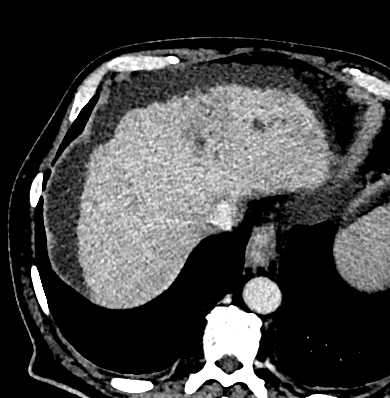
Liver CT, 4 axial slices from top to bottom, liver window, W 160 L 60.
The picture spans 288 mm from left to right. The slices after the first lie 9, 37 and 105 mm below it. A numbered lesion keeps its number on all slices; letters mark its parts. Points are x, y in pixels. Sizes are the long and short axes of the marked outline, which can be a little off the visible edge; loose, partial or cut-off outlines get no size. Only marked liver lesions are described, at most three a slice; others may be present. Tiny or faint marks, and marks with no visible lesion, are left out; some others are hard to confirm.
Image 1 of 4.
This slice shows two marked liver lesions. (1) Lobulated mildly hypoattenuating mass lesion in the left liver lobe, at (202, 134). It is larger on the slices below. (2) Hypoattenuating lesion, 10 x 8 mm, in the left hepatic lobe, at (257, 124). Lesion 1 measures about 70 HU against about 85 HU in the liver around it. Its outline is notched, as when neighboring lesions touch.
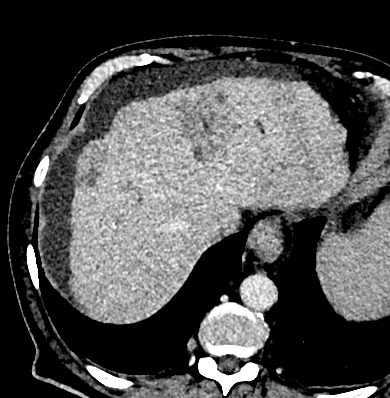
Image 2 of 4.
There are three marked areas on this slice; they are parts of two liver lesions. (1a) Faintly hypoattenuating part, in the left liver lobe, at (205, 127). (3) Hypoattenuating lesion, in the right lobe, at (92, 172). (1b) 7 mm hypoattenuating part in the left liver lobe, at (219, 99). Part 1a is hypoattenuating to the liver parenchyma by about 15 HU (70 versus 85 HU).
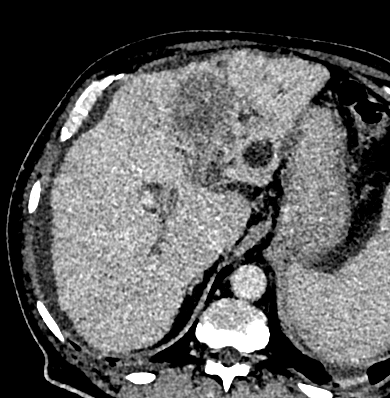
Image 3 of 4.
This slice shows at least two marked liver lesions. (1) Large hypoattenuating lesion in the left hepatic lobe, at (205, 109). (4) 24 x 21 mm hypoattenuating lesion in the left lobe, at (258, 154). Lesion 1 measures about 55 HU against about 80 HU in the liver around it.
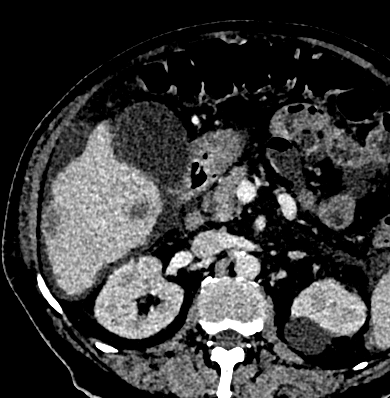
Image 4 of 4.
Two focal liver lesions are marked on this slice. (5) 20 x 12 mm hypoattenuating lesion in the right hepatic lobe, at (51, 218). (6) Hypoattenuating focal lesion in the right liver lobe, at (141, 210). It is larger on the slices above. Lesion 5 measures about 45 HU against about 80 HU in the liver around it.
Summary: Six marked liver lesions are seen on these slices in both lobes.